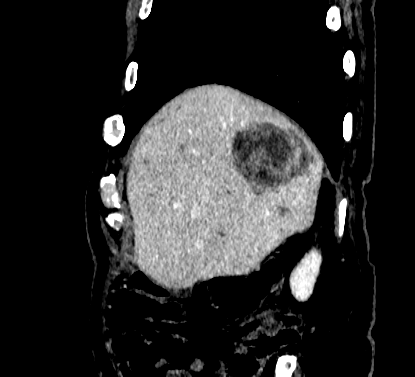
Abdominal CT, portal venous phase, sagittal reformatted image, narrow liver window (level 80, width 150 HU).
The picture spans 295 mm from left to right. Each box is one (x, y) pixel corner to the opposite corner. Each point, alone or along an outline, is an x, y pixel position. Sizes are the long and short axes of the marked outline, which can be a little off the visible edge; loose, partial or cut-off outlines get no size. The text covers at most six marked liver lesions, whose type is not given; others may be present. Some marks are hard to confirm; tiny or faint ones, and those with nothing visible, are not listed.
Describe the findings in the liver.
This plane shows a rounded hypoattenuating mass in the right lobe, posteriorly, about 57 by 53 mm.
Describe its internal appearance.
It measures about 55 HU against about 105 HU in the liver around it. It is partially enhancing, ranging from about 25 to 85 HU.
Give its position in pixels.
Its bounding box is (233, 122) to (307, 195).